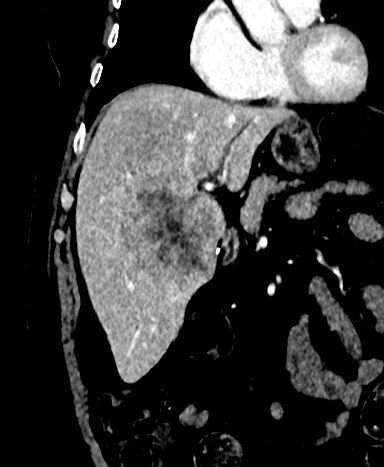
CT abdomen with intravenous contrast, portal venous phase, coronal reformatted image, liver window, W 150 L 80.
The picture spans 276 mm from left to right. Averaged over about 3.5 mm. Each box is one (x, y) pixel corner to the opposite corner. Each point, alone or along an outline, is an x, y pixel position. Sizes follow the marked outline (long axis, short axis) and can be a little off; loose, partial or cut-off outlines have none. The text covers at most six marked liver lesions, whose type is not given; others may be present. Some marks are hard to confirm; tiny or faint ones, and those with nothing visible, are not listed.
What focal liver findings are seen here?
This plane shows a hypoattenuating mass in the liver, about 8.0 x 6.7 cm.
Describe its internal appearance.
It is hypoattenuating to the liver parenchyma by about 25 HU (75 versus 100 HU). It enhances unevenly, from about 40 to 95 HU.
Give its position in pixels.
Its edge follows 153,179 168,179 181,195 196,196 200,206 211,207 213,210 216,233 208,249 208,269 184,286 164,277 157,279 149,269 140,265 139,252 129,247 125,240 125,228 132,223 132,216 137,210 137,195.